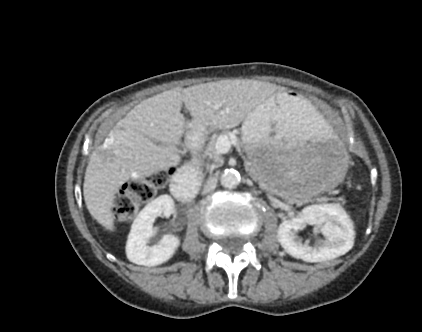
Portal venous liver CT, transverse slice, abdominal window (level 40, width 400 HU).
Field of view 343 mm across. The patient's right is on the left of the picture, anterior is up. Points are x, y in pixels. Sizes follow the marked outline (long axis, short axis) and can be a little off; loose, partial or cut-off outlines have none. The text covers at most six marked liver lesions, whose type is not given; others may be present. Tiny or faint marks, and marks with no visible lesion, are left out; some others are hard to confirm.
{"findings": "A hypoattenuating lesion is seen in the right lobe; it measures about 1.2 x 0.9 cm on this slice.", "appearance": "It is hypoattenuating to the liver parenchyma by about 30 HU (85 versus 115 HU).", "position": "(106, 155).", "impression": "Hypoattenuating lesion in the right lobe, 1.2 cm on this slice."}